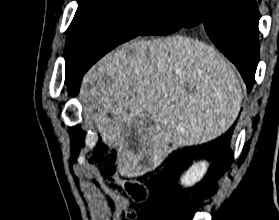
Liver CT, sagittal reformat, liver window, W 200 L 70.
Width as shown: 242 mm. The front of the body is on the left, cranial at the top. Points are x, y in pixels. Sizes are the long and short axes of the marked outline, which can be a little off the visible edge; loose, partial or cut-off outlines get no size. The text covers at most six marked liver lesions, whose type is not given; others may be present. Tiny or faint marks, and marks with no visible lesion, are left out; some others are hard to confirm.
Findings: This plane shows at least four marked liver lesions. (1) Large slightly hypoattenuating lesion in the right lobe, at (135, 132). (2) 10 by 8 mm oval hypoattenuating lesion in the right hepatic lobe, posteriorly, at (189, 88). (3) Hypoattenuating focal lesion, 6 by 4 mm, in the right liver lobe, at (129, 52). (4) Hypoattenuating focal lesion, 4 mm, in the right liver lobe, at (170, 144). At this size, lesions 3 and 4 are too small to characterize. Lesion 1 is hypoattenuating to the liver parenchyma by about 15 HU (65 versus 80 HU). Its outline is notched, as when neighboring lesions touch.
Impression: Multiple liver lesions in the right lobe. All are hypoattenuating to the liver.